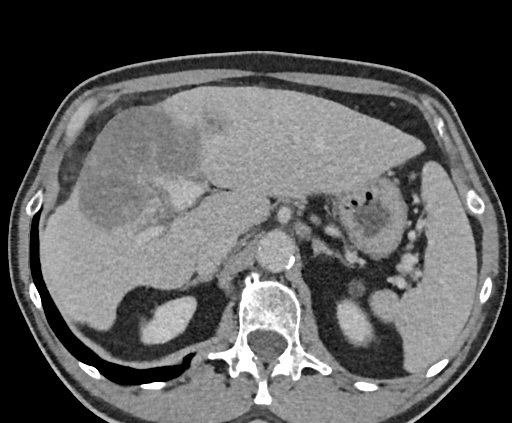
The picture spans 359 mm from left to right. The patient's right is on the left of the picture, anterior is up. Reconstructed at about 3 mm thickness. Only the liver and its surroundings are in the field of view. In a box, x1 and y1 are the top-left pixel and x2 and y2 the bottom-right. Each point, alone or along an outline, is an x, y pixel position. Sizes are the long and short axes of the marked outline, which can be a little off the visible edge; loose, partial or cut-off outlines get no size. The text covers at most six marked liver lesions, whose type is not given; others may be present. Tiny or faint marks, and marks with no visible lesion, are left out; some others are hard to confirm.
CT of the upper abdomen with intravenous contrast, portal venous phase, axial image, soft-tissue window.
Description: This slice shows a large poorly enhancing, hypoattenuating lesion mostly in the right hepatic lobe, subcapsular. Its attenuation is about 45 HU; the adjacent liver is about 95 HU. It could be a cluster of lesions or two adjacent lesions that have merged. Location on the image: (118, 183).
Conclusion: Large poorly enhancing, hypoattenuating lesion mostly in the right hepatic lobe.